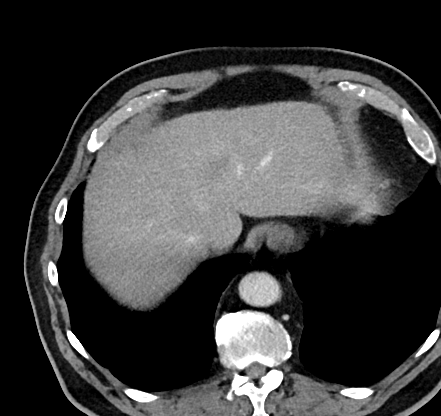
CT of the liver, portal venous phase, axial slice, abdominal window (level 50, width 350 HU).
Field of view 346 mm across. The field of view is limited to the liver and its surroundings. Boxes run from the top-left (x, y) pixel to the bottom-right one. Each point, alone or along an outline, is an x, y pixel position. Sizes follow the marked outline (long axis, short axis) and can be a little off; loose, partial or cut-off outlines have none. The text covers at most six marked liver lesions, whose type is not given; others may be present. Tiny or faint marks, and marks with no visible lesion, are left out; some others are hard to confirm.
There is an ovoid hypoattenuating lesion in the left hepatic lobe, measuring about 22 by 15 mm. Its attenuation is about 70 HU; the adjacent liver is about 95 HU. Its edge follows 220,156 226,156 228,158 227,165 220,177 211,179 206,174 206,166 209,161 215,157.